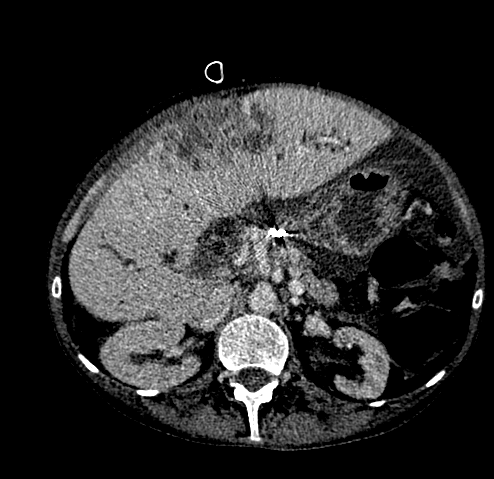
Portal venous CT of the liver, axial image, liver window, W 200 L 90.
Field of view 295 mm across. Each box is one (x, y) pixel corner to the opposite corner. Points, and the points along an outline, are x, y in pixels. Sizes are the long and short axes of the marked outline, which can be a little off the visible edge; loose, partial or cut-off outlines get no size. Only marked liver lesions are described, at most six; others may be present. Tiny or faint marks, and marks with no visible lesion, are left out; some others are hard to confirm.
{"findings": "There is a hypoattenuating mass lesion mostly in the left hepatic lobe, measuring about 7.1 x 3.8 cm.", "appearance": "It is hypoattenuating to the liver parenchyma by about 35 HU (70 versus 105 HU). It is partially enhancing, ranging from about 35 to 100 HU.", "position": "(162, 101) to (274, 169).", "impression": "Hypoattenuating mass lesion mostly in the left hepatic lobe, 7.1 cm on this slice."}